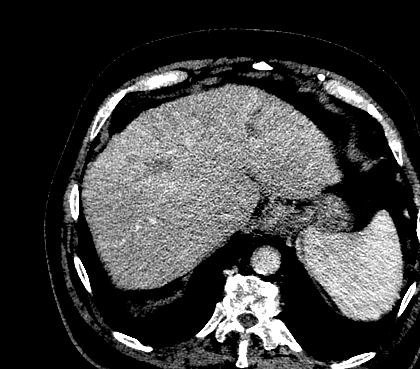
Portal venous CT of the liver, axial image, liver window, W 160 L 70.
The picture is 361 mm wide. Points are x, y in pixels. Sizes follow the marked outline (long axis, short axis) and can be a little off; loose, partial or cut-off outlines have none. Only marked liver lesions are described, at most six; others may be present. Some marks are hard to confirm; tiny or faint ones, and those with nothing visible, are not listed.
This slice shows a mildly hypoattenuating focal lesion in the left liver lobe. It is larger on the slices below. It measures about 80 HU against about 90 HU in the liver around it. Location on the image: (259, 119).